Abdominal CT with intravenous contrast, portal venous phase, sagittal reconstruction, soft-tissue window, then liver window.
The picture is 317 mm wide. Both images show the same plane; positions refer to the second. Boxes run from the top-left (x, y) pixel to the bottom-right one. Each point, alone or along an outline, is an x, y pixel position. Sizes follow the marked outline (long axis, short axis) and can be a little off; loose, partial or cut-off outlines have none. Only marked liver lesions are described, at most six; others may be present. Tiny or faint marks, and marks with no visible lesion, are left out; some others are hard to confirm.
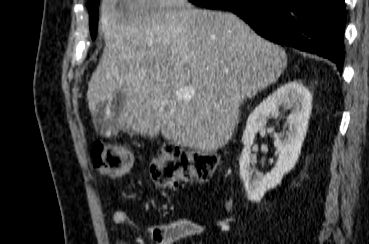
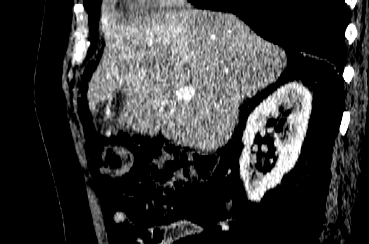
- Findings: At least two marked liver lesions are seen on this plane. (1) Hypoattenuating lesion, in the liver, at (137, 13). (2) Hypoattenuating lesion in the liver, at (125, 66).
- Appearance: Lesion 1 measures about 60 HU against about 95 HU in the liver around it.
- Impression: Multiple liver lesions.